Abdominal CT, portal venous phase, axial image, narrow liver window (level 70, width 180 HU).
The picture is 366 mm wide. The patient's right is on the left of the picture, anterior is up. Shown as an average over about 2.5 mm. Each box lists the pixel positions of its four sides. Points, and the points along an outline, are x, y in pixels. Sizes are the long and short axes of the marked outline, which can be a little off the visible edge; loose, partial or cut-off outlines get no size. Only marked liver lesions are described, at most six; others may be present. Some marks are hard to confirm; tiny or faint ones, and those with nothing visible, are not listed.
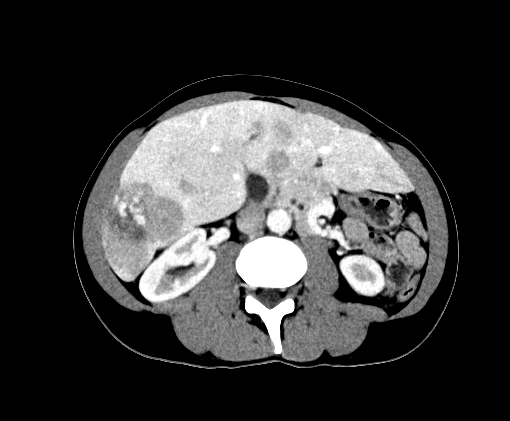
On this image: There are at least four marked areas on this slice; they are parts of at least three liver lesions. (1) Oval heterogeneously enhancing mass, 56 x 43 mm, in the right hepatic lobe, within left=105, top=183, right=183, bottom=242. (2a) 18 x 16 mm round part in the liver, within left=266, top=149, right=289, bottom=173. (2b) Part, 16 x 14 mm, in the left lobe, within left=273, top=122, right=292, bottom=142. (3) Oval lesion in the right liver lobe, at (185, 185). It is larger on the slices above. Lesion 1's values run from about 55 to 125 HU.
Conclusion: Multiple liver lesions in both lobes, up to 5.6 cm here.